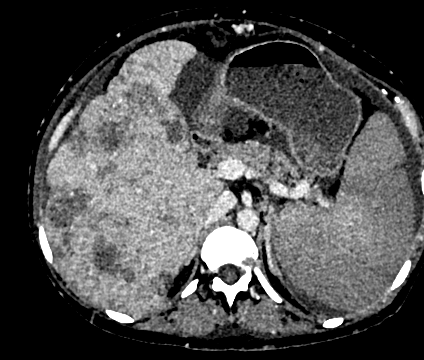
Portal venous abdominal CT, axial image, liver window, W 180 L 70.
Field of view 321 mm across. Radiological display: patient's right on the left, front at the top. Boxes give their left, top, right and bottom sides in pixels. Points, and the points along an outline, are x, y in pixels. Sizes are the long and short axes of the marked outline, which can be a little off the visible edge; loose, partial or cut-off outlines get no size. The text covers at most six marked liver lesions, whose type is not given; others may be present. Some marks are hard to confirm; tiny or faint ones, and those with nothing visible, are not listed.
{"findings": "There are seven marked areas on this slice; they are parts of four liver lesions. (1a) Large hypoattenuating part, mainly in the right lobe, at (142, 100). (1b) Lobulated hypoattenuating part in the right lobe, at (69, 207). (1c) 45 x 24 mm oval hypoattenuating part in the right liver lobe, toward the back, outline (98, 234) (102, 235) (108, 241) (114, 243) (126, 258) (131, 262) (135, 273) (135, 278) (133, 281) (126, 282) (119, 277) (101, 273) (94, 267) (90, 259) (90, 249) (95, 237). (2) 19 x 17 mm hypoattenuating, poorly enhancing lesion in the liver, outline (171, 120) (179, 120) (183, 124) (185, 130) (183, 138) (176, 143) (171, 143) (166, 138) (164, 122). (1d) Hypoattenuating part in the right hepatic lobe, at (106, 172). (3) Hypoattenuating lesion, in the right liver lobe, at (167, 218). It is larger on the slices below.", "appearance": "Part 1a measures about 65 HU against about 95 HU in the liver around it. It could be a cluster of lesions or two adjacent lesions that have merged.", "impression": "Multiple liver lesions. All are hypoattenuating to the liver."}